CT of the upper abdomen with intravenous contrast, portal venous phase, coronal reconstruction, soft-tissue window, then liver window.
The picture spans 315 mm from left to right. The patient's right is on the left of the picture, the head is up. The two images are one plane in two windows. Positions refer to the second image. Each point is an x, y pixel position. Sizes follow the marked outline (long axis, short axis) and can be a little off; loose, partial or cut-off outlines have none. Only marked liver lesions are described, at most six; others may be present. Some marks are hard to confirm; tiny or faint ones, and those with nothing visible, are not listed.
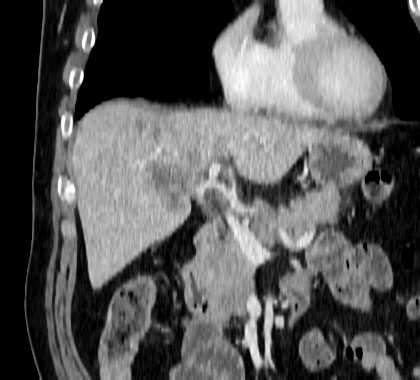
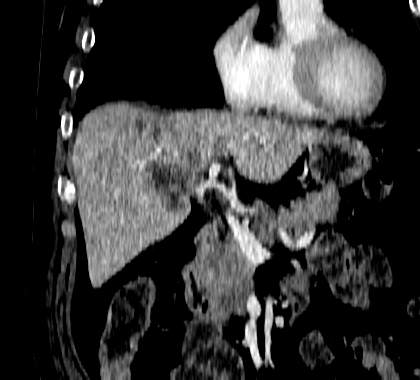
Findings: This plane shows two marked liver lesions. (1) Hypoattenuating lesion, in the liver, at (173, 179). (2) Poorly enhancing, hypoattenuating lesion, 1.0 x 0.8 cm, in the right hepatic lobe, at (140, 124). Lesion 1 measures about 70 HU against about 115 HU in the liver around it. It enhances only in part, measuring from about 35 to 105 HU.
Conclusion: Multiple liver lesions.